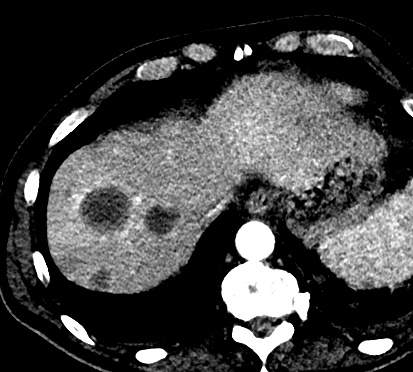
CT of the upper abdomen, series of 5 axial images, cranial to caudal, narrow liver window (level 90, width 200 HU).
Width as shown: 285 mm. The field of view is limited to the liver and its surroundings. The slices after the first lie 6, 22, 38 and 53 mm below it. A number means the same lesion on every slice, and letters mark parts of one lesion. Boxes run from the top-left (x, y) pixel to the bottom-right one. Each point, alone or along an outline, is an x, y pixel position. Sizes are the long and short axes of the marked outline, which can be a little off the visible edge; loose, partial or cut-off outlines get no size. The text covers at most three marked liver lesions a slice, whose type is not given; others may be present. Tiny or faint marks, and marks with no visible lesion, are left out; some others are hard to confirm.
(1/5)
Three marked liver lesions are seen on this slice. (1) Hypoattenuating lesion, 35 x 31 mm, in the right hepatic lobe, within (81, 186) to (130, 232). (2) Rounded hypoattenuating lesion, 25 x 21 mm, in the right lobe, within (145, 206) to (179, 235). (3) 15 x 13 mm rounded hypoattenuating lesion in the right liver lobe, toward the back, abutting the liver capsule, within (91, 269) to (110, 288). Lesion 1 is hypoattenuating to the liver parenchyma by about 75 HU (40 versus 115 HU).
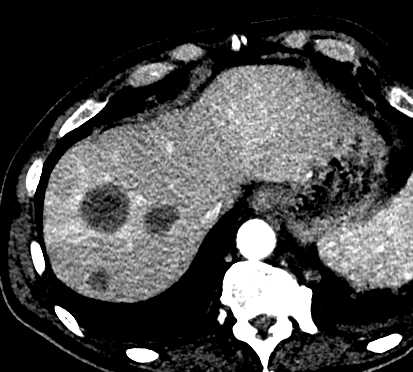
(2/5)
Three focal liver lesions are marked on this slice. (1) 35 x 33 mm hypoattenuating mass in the right hepatic lobe, within (80, 184) to (129, 232). (2) 25 x 20 mm hypoattenuating lesion in the right lobe, within (144, 205) to (178, 233). (3) 17 x 15 mm round hypoattenuating focal lesion in the right hepatic lobe, posteriorly, within (88, 268) to (109, 292). Lesion 1's attenuation is about 40 HU; the adjacent liver is about 120 HU. It is well circumscribed.
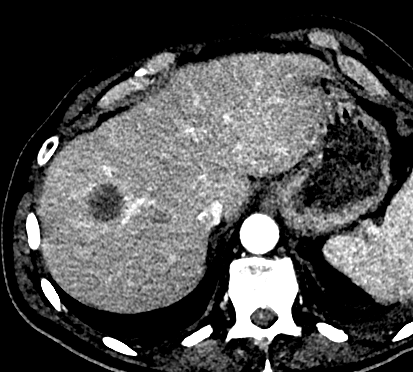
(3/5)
Two focal liver lesions are marked on this slice. (1) Round hypoattenuating focal lesion, 27 x 25 mm, in the right liver lobe, within (88, 185) to (123, 221). (2) Hypoattenuating lesion in the right liver lobe, at (159, 217). This slice passes near its lower end. Lesion 1's attenuation is about 45 HU; the adjacent liver is about 115 HU.
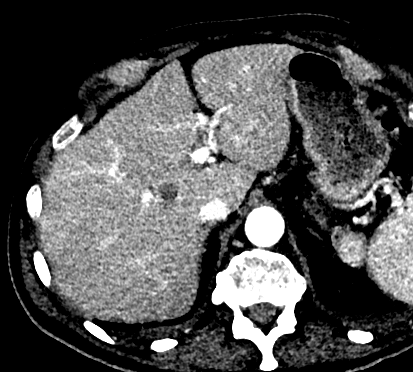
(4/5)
(4) A round hypoattenuating lesion is seen in the right lobe; it measures about 12 x 11 mm on this slice. Its attenuation is about 55 HU; the adjacent liver is about 115 HU. Its margin is well defined. It lies within (161, 185) to (176, 202).
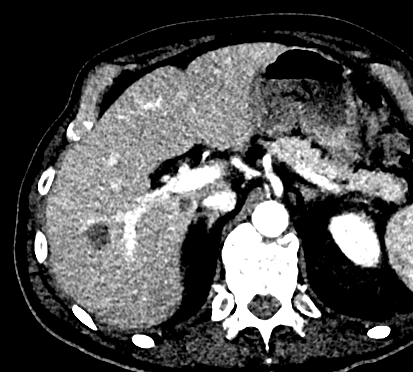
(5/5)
Two focal liver lesions are marked on this slice. (5) 18 x 17 mm hypoattenuating lesion in the right hepatic lobe, within (86, 223) to (109, 248). (6) 8 mm hypoattenuating lesion in the right lobe, within (180, 199) to (190, 209). Lesion 6 is too small to characterize. Lesion 5's attenuation is about 55 HU; the adjacent liver is about 120 HU. It is well defined.
IMPRESSION: Six marked liver lesions are seen on these slices in the right lobe. The largest is 3.5 x 3.4 x 4.3 cm in extent (transverse x anteroposterior x craniocaudal), about 27 mL.